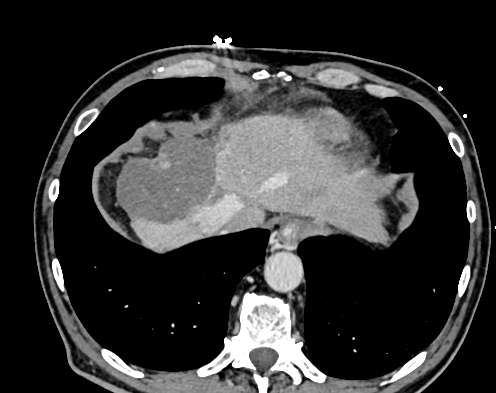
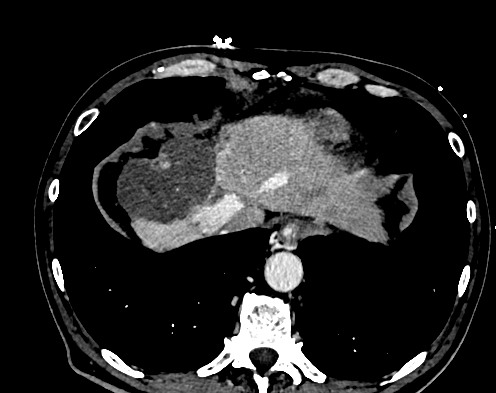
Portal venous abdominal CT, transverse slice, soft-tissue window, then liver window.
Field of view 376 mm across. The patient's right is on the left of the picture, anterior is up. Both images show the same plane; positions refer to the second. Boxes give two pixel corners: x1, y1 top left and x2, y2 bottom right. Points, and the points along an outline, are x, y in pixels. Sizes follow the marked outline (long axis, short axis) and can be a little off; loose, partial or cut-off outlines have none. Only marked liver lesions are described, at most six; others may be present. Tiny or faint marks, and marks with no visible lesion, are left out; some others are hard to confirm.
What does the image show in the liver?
Two marked liver lesions are seen on this slice. (1) Large poorly enhancing, hypoattenuating lesion, in the liver, at (163, 192). (2) Hypoattenuating lesion in the left lobe, at (309, 191). This slice passes near its upper end.
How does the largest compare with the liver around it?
Lesion 1 measures about 50 HU against about 115 HU in the liver around it.